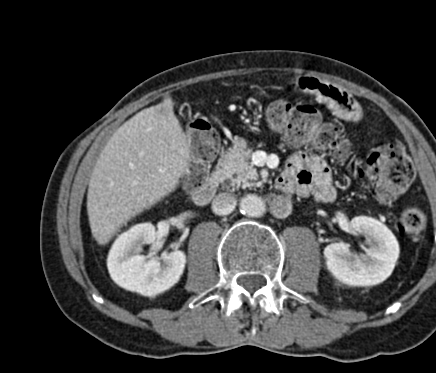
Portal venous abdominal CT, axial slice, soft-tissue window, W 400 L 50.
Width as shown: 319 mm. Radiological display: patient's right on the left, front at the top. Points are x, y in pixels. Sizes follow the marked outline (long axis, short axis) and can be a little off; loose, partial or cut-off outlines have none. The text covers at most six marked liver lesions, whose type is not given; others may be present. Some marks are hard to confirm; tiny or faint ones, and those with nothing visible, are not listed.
Description: A hypoattenuating focal lesion is seen in the liver; it measures about 0.8 x 0.6 cm on this slice. Position: (162, 111).
Summary: Hypoattenuating focal lesion, 8 mm, in the liver.